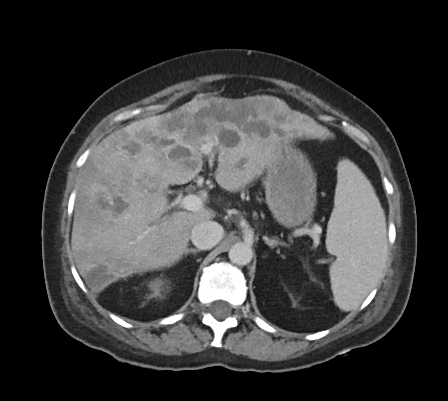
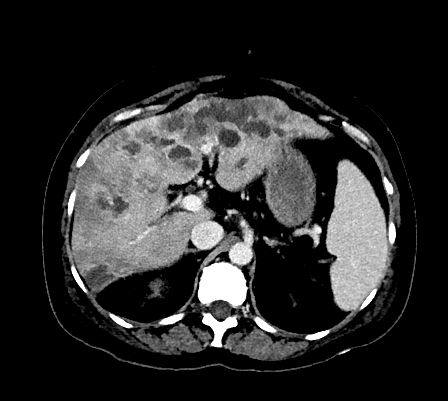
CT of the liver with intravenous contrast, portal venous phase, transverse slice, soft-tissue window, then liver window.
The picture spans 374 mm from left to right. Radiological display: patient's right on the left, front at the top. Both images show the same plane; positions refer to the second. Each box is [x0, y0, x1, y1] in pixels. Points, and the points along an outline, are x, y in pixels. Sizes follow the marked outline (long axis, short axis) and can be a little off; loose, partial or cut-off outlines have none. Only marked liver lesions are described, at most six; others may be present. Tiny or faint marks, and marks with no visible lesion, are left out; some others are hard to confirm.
At least five marked liver lesions are seen on this slice. (1) Large hypoattenuating mass, mainly in the left lobe, subcapsular, at (176, 139). (2) Lobulated hypoattenuating lesion, in the right lobe, toward the back, subcapsular, at (101, 275). This slice passes near its lower end. (3) Lobulated hypoattenuating mass lesion in the right hepatic lobe, at (115, 201). (4) Round hypoattenuating lesion, 19 x 16 mm, in the left liver lobe, within [218, 128, 239, 147]. (5) Oval hypoattenuating lesion, 11 x 7 mm, in the left liver lobe, within [236, 158, 246, 168]. Lesion 1's attenuation is about 45 HU; the adjacent liver is about 80 HU. It enhances only in part, measuring from about 20 to 85 HU. It could be a cluster of lesions or two adjacent lesions that have merged.